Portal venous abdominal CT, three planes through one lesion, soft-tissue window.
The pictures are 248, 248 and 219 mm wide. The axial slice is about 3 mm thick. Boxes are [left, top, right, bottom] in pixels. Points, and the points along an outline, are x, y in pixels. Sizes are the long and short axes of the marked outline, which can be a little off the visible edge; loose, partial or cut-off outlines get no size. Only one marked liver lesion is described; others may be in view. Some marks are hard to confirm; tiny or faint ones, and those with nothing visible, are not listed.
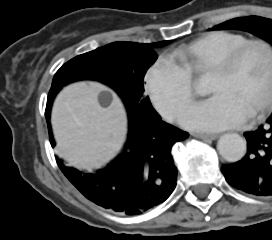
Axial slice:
This slice shows a round hypoattenuating lesion in the right hepatic lobe, about 16 by 14 mm. It measures about 5 HU against about 110 HU in the liver around it. It is well circumscribed. It lies within [98, 90, 112, 107].
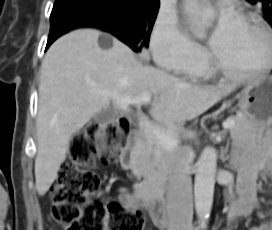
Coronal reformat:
16 by 15 mm. Location on the image: [98, 33, 112, 49].
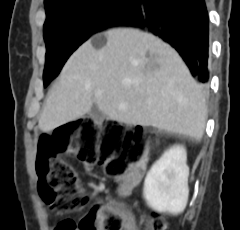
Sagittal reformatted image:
17 by 14 mm. Location on the image: [91, 33, 106, 49].
Summary: The lesion spans 14 mm transverse, 16 mm anteroposterior and 16 mm craniocaudal, volume about 1.9 mL.